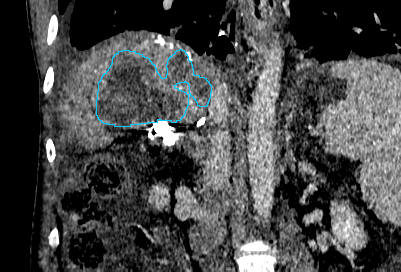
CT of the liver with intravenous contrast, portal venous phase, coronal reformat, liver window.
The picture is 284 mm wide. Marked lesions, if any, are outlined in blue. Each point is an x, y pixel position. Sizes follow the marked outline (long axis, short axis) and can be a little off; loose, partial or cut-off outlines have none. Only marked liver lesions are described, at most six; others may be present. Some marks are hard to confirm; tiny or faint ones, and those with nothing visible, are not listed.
Description: This plane shows a hypoattenuating, poorly enhancing mass lesion in the right liver lobe, about 83 by 52 mm overall. Its attenuation is about 35 HU; the adjacent liver is about 70 HU. Its outline is notched, as when neighboring lesions touch.
Conclusion: Hypoattenuating, poorly enhancing mass lesion in the right liver lobe, up to 8.3 cm here.